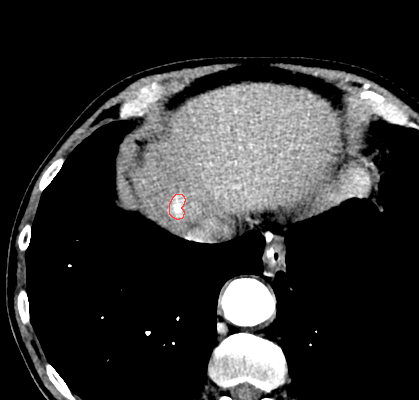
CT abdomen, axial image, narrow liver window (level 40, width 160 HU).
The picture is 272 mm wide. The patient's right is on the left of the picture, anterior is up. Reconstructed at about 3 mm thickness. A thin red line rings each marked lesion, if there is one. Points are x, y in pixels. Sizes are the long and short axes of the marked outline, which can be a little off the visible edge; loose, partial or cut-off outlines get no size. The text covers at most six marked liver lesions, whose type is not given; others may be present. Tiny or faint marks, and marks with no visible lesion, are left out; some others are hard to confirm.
{"findings": "Oval hyperattenuating focal lesion in the liver, about 1.6 x 0.9 cm.", "appearance": "It is hyperattenuating to the liver parenchyma by about 55 HU (110 versus 55 HU).", "impression": "Oval hyperattenuating focal lesion in the liver, up to 1.6 cm here."}